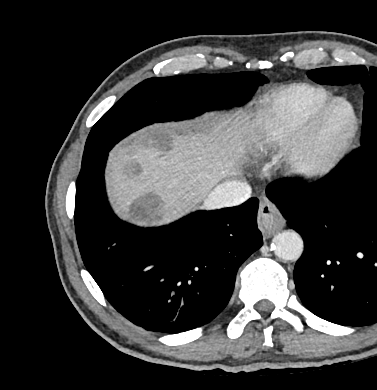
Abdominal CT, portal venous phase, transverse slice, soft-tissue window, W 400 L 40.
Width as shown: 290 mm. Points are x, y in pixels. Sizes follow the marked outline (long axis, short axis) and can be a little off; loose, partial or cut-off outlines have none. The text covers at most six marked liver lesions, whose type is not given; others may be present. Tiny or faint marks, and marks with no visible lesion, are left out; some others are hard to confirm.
This slice shows three marked areas, which belong to two liver lesions. (1a) Hypoattenuating, poorly enhancing part mainly in the right lobe, abutting the liver capsule, at (157, 138). It is larger on the slices below. (2) 28 by 23 mm poorly enhancing, hypoattenuating lesion in the right liver lobe, at (149, 207). (1b) Hypoattenuating part in the right hepatic lobe, at (132, 169). It is larger on the slices below. Part 1a's attenuation is about 60 HU; the adjacent liver is about 110 HU.